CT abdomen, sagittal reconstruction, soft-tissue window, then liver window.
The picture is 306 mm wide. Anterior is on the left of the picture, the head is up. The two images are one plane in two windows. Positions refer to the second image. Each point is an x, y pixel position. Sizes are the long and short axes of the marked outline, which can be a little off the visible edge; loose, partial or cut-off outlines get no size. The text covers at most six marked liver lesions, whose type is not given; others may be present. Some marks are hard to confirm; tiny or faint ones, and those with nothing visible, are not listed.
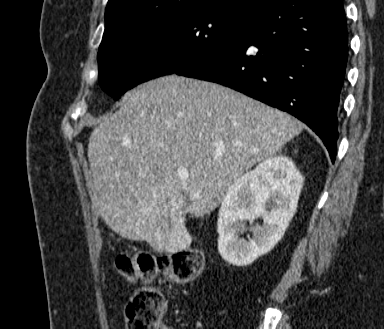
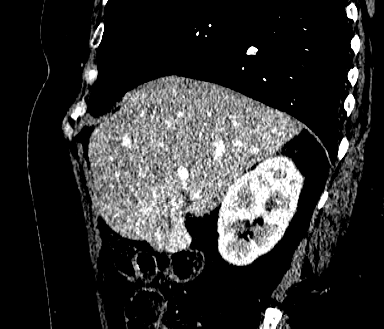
Findings: There is a hypoattenuating focal lesion in the right hepatic lobe. Position: (185, 197).
IMPRESSION: Hypoattenuating focal lesion in the right hepatic lobe on this plane.